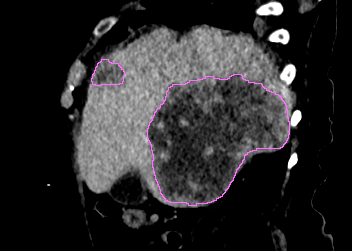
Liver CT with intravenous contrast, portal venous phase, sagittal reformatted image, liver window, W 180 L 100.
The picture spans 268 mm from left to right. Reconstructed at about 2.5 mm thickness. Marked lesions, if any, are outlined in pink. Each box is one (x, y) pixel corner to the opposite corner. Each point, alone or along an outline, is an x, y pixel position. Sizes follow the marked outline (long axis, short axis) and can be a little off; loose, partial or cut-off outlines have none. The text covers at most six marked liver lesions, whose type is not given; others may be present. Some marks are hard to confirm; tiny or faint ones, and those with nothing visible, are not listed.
Findings: This plane shows two marked areas that join into one lesion outside it. (1a) 11.7 x 8.0 cm hypoattenuating part in the right liver lobe, at (199, 136). (1b) 2.5 x 1.9 cm ovoid hypoattenuating part in the right lobe, anteriorly, at (106, 73). Part 1a's attenuation is about 50 HU; the adjacent liver is about 110 HU. It enhances only in part, measuring from about 30 to 85 HU.